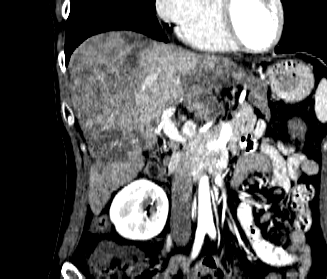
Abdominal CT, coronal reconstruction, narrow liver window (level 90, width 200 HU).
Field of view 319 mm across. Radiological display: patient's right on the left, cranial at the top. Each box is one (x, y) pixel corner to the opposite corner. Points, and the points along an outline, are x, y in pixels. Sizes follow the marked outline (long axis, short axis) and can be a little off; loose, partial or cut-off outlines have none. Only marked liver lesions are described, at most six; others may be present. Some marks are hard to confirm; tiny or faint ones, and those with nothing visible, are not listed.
FINDINGS: At least three marked liver lesions are seen on this plane. (1) Large hypoattenuating mass lesion in the right liver lobe, at (111, 94). (2) Hypoattenuating mass lesion, in the liver, at (200, 83). (3) Hypoattenuating lesion, in the right liver lobe, at (85, 70). Lesion 1's attenuation is about 80 HU; the adjacent liver is about 100 HU. It may consist of adjoining lesions.
Conclusion: Multiple liver lesions. All are hypoattenuating to the liver.